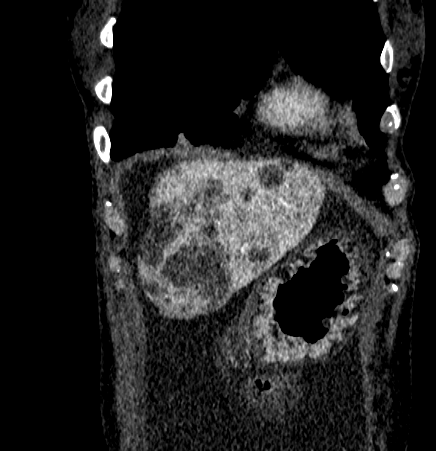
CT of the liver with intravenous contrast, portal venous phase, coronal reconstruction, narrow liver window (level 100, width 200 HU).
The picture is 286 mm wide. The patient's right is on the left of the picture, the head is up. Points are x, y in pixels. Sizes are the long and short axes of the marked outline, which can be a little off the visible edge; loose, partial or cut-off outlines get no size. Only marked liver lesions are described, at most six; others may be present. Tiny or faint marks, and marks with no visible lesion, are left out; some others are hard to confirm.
Description: There are five marked areas on this plane; they are parts of two liver lesions. (1a) Large lobulated hypoattenuating part, in the liver, at (179, 237). (2a) Lobulated poorly enhancing, hypoattenuating part, 26 x 16 mm overall, in the left lobe, at (270, 176). (1b) 15 x 14 mm round poorly enhancing, hypoattenuating part in the left liver lobe, at (258, 256). (2b) Hypoattenuating part, 9 x 7 mm, in the left hepatic lobe, at (246, 195). (1c) Hypoattenuating part, 8 x 6 mm, in the liver, at (175, 165). Part 1a's attenuation is about 65 HU; the adjacent liver is about 120 HU. It enhances only in part, measuring from about 35 to 115 HU. It may consist of adjoining lesions.
Conclusion: Multiple liver lesions. All are hypoattenuating to the liver.